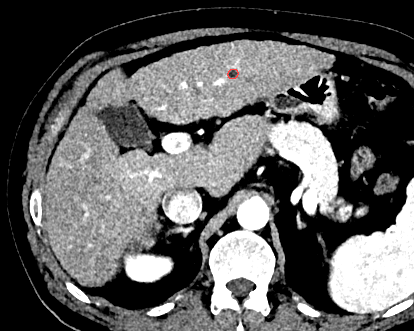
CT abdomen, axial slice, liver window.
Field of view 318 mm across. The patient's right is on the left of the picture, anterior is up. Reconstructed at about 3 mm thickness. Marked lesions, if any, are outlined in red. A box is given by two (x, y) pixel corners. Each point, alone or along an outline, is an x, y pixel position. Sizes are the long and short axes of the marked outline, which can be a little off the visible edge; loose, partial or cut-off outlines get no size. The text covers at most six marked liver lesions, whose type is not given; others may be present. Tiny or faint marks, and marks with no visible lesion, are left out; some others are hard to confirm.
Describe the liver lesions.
Hypoattenuating lesion in the left liver lobe, about 0.7 cm. At this size it is too small to characterize.